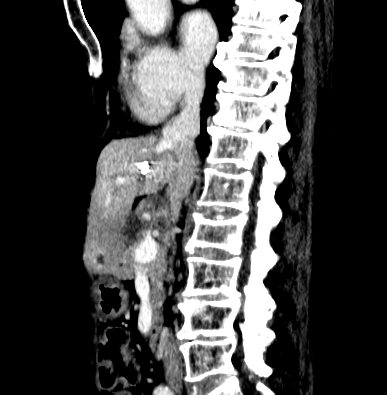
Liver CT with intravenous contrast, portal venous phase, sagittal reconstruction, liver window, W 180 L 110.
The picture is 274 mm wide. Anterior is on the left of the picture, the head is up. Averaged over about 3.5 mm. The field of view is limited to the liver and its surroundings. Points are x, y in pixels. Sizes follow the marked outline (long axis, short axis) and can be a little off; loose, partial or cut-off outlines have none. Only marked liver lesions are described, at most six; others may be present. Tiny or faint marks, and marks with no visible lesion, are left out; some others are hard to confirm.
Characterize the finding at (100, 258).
Hypoattenuating lesion in the left liver lobe. Only its margin lies in this plane.
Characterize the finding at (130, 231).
Hypoattenuating, poorly enhancing focal lesion in the liver, about 18 x 9 mm. Its attenuation is about 50 HU; the adjacent liver is about 110 HU.